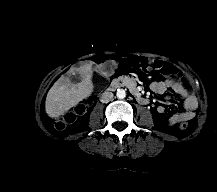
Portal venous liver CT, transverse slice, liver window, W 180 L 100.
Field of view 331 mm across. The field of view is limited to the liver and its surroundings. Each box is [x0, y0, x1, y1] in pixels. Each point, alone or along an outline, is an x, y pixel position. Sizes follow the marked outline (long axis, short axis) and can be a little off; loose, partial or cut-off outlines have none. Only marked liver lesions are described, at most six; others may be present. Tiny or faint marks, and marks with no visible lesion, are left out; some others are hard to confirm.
On this image: One marked liver lesion appears as three separate parts on this slice. (1a) Hypoattenuating part in the liver, at (108, 67). This slice passes near its lower end. (1b) Round hypoattenuating, poorly enhancing part, in the right hepatic lobe, at (75, 77). It is larger on the slices above. (1c) Rounded poorly enhancing, hypoattenuating part, in the liver, at (76, 64). It is larger on the slices above. Part 1a's attenuation is about 65 HU; the adjacent liver is about 105 HU.